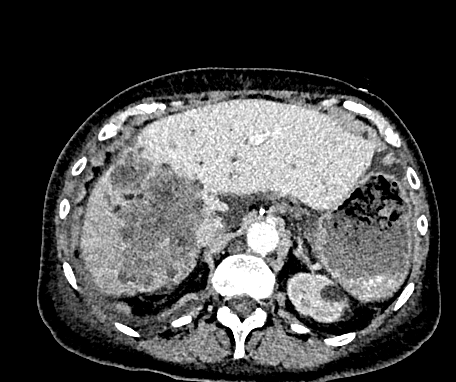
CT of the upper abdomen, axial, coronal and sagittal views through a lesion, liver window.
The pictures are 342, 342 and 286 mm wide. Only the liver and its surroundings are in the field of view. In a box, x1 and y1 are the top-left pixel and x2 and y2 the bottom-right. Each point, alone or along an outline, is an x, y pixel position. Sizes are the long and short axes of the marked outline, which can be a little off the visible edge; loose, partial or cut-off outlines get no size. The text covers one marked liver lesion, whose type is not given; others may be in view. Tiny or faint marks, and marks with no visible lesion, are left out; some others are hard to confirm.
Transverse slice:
This slice shows a hypoattenuating lesion mostly in the right hepatic lobe, about 105 by 64 mm. It measures about 40 HU against about 70 HU in the liver around it. It lies within x1=110 y1=151 x2=203 y2=288.
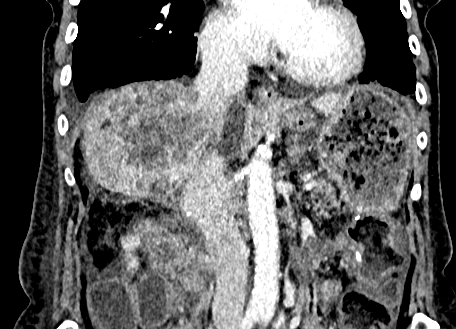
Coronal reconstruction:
Position: (162, 128).
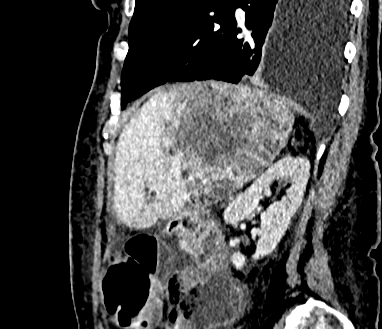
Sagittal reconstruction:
Location on the image: (225, 133).
Impression: Hypoattenuating lesion mostly in the right hepatic lobe.